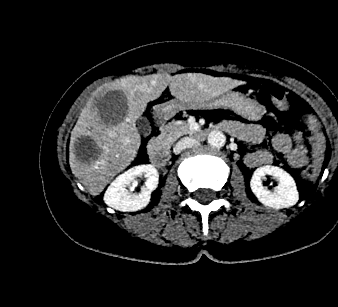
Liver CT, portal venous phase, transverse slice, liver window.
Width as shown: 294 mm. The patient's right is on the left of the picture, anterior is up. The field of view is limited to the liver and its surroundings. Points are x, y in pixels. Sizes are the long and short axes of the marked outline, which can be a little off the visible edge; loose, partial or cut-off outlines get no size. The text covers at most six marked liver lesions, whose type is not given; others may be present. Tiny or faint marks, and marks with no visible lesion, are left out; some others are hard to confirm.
Two focal liver lesions are marked on this slice. (1) 3.3 x 3.2 cm rounded poorly enhancing, hypoattenuating lesion in the right hepatic lobe, toward the front, at (111, 107). (2) 2.6 x 2.4 cm round hypoattenuating, poorly enhancing focal lesion in the right hepatic lobe, at (85, 149). Lesion 1's attenuation is about 50 HU; the adjacent liver is about 100 HU.